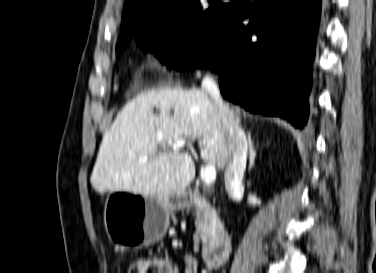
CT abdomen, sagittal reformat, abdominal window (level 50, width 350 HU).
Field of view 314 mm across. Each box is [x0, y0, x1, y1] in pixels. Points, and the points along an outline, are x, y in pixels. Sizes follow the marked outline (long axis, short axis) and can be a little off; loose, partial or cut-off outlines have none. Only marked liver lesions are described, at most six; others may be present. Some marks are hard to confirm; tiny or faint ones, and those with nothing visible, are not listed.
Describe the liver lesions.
This plane shows two marked liver lesions. (1) 10 x 7 mm oval hypoattenuating lesion in the liver, within [152, 105, 159, 116]. (2) 8 x 5 mm hypoattenuating lesion in the liver, within [169, 108, 174, 116]. Lesion 2 is too small to characterize.
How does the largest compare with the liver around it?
Lesion 1 is hypoattenuating to the liver parenchyma by about 115 HU (35 versus 150 HU). It is well defined.